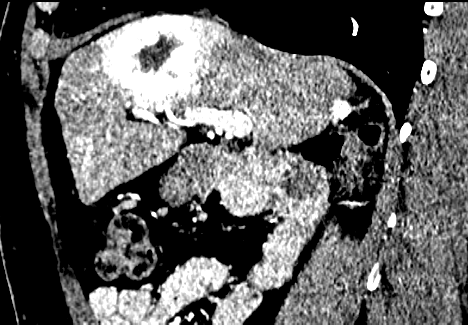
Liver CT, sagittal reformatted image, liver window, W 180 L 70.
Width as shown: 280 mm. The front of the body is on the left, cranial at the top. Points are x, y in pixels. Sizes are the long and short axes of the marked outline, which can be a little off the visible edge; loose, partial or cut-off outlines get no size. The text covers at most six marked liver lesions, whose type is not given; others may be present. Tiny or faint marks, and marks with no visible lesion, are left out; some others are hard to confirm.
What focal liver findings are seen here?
There is a large heterogeneous mass lesion in the liver, subcapsular.
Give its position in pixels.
Location on the image: (158, 57).